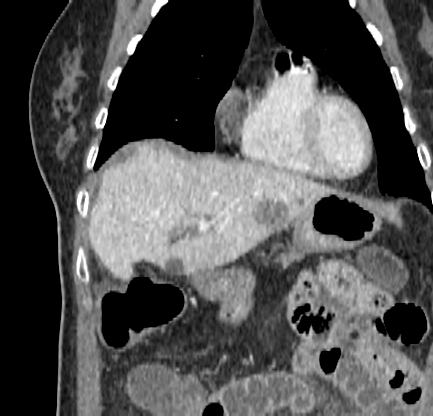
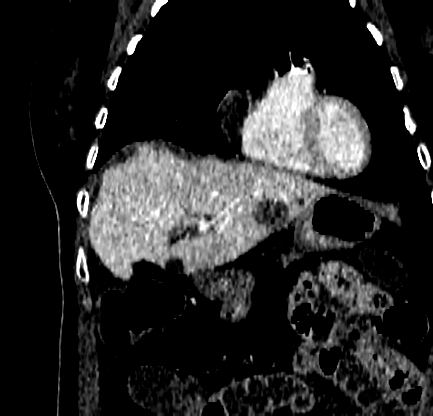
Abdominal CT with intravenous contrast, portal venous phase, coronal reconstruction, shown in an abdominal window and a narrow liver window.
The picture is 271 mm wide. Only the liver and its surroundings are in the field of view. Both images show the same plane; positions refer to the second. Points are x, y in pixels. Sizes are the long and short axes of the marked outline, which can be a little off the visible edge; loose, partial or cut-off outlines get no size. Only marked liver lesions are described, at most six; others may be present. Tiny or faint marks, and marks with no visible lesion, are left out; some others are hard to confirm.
This plane shows at least two marked liver lesions. (1) Poorly enhancing, hypoattenuating lesion, 2.3 x 2.0 cm, in the left hepatic lobe, at (272, 215). (2) Hypoattenuating lesion in the liver, at (173, 266). Lesion 1 is hypoattenuating to the liver parenchyma by about 75 HU (55 versus 130 HU). It is well circumscribed.